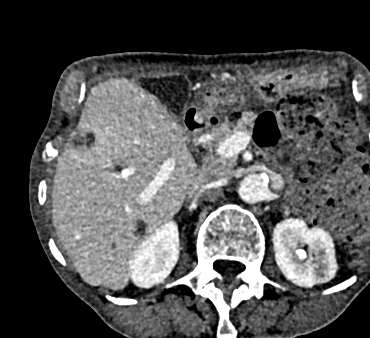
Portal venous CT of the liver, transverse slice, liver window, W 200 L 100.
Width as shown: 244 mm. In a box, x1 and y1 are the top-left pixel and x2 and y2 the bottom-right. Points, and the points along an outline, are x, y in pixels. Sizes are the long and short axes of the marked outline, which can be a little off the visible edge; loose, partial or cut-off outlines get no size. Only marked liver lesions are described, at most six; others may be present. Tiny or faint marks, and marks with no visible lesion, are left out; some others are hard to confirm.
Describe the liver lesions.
At least two marked liver lesions are seen on this slice. (1) Hypoattenuating focal lesion, 1.6 x 0.9 cm, in the right lobe, outline 76,133 83,135 86,133 92,133 92,143 90,145 74,145 71,138. (2) 0.9 x 0.7 cm hypoattenuating lesion in the right liver lobe, posteriorly, outline 138,221 143,221 145,223 145,230 142,233 139,233 136,230. Lesion 2 is too small to characterize.
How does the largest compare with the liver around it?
Lesion 1's attenuation is about 70 HU; the adjacent liver is about 130 HU. Its margin is well defined.